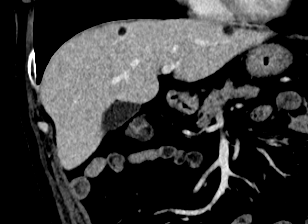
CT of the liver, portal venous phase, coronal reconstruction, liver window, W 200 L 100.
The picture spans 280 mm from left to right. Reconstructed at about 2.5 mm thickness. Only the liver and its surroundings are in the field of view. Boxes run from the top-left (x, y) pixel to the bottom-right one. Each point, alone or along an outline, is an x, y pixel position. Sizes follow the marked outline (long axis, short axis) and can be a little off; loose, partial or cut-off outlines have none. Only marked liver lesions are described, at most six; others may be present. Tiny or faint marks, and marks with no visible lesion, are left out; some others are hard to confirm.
Two marked liver lesions are seen on this plane. (1) 12 by 11 mm round hypoattenuating lesion in the left lobe, outline 225,24 230,24 233,27 233,32 230,35 225,34 223,32 223,26. (2) Hypoattenuating focal lesion, 8 mm, in the liver, outline 122,26 124,27 125,32 121,35 118,32 120,27. At this size, lesion 2 is too small to characterize. Lesion 1 is hypoattenuating to the liver parenchyma by about 90 HU (30 versus 120 HU).